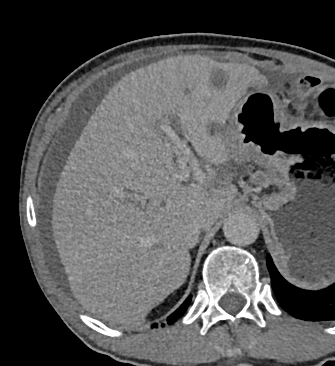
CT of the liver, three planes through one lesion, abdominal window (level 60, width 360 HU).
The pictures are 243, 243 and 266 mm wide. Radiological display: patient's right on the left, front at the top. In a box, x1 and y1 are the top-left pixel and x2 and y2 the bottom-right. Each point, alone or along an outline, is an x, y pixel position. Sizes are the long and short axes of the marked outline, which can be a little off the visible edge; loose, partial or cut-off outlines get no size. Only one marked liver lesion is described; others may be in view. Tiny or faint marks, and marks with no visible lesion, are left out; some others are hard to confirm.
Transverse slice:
A rounded hypoattenuating lesion is seen in the left lobe; it measures about 16 by 15 mm on this slice. It is hypoattenuating to the liver parenchyma by about 50 HU (30 versus 80 HU). Position: x1=209 y1=68 x2=228 y2=89.
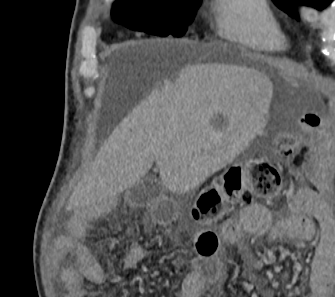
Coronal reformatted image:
15 by 15 mm. Its bounding box is x1=209 y1=111 x2=228 y2=131.
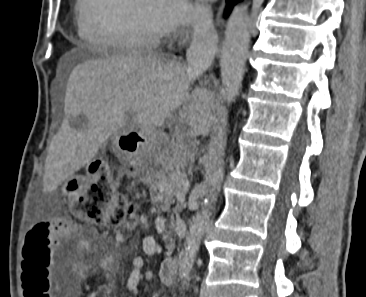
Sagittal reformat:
16 by 14 mm. Position: x1=69 y1=111 x2=89 y2=131.
Conclusion: The lesion spans 15 mm transverse, 16 mm anteroposterior and 15 mm craniocaudal, volume about 1.6 mL.